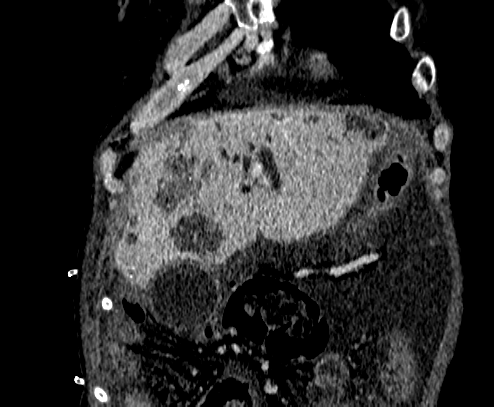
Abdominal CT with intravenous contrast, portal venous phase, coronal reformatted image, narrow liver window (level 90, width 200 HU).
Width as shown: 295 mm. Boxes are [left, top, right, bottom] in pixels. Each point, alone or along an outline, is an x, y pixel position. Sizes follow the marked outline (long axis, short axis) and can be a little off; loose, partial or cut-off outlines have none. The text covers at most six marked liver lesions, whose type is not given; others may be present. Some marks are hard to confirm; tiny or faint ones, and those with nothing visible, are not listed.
Description: At least three marked liver lesions are seen on this plane. (1) Hypoattenuating lesion, 6.7 x 3.9 cm overall, in the liver, within [154, 152, 224, 258]. (2) Poorly enhancing, hypoattenuating lesion, 2.4 x 1.4 cm, in the left lobe, within [344, 110, 381, 138]. (3) Hypoattenuating lesion, 0.7 cm, in the liver, within [125, 233, 136, 243]. At this size, lesion 3 is too small to characterize. Lesion 1 measures about 55 HU against about 105 HU in the liver around it. It enhances only in part, measuring from about 25 to 100 HU. It may consist of adjoining lesions.
Conclusion: Multiple liver lesions, up to 6.7 cm here. All are hypoattenuating to the liver.